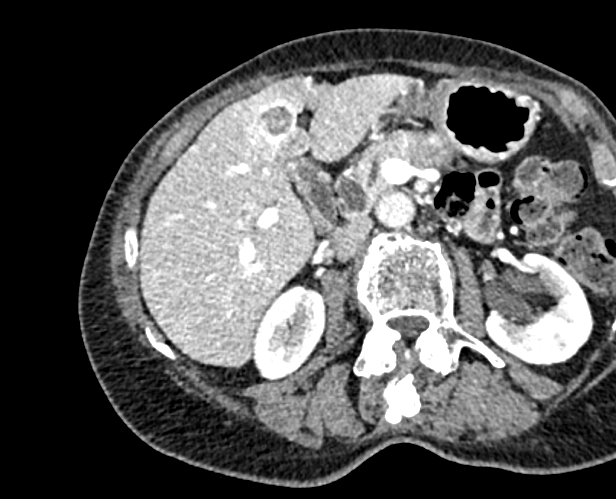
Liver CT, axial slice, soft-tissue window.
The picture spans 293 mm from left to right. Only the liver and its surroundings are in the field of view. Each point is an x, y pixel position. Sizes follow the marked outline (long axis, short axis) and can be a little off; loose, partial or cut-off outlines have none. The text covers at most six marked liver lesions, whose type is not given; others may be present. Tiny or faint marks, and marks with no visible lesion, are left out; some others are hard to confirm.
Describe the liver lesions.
There is a hypoattenuating focal lesion in the liver, measuring about 15 x 14 mm.
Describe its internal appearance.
It is hypoattenuating to the liver parenchyma by about 70 HU (105 versus 175 HU). Its margin is well defined.